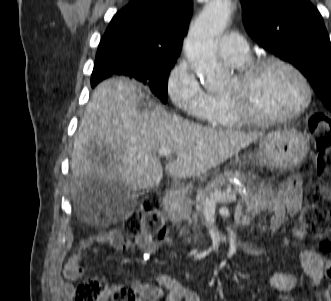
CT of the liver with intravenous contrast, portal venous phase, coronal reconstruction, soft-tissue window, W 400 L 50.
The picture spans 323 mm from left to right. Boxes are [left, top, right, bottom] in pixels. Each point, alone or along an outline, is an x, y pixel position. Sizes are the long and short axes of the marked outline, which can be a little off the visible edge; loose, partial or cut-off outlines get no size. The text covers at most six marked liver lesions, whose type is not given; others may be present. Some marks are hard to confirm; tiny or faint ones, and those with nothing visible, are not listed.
On this image: This plane shows at least two marked liver lesions. (1) Hypoattenuating mass lesion in the right lobe, at (104, 158). (2) Rounded hypoattenuating lesion, 20 by 17 mm, in the liver, abutting the liver capsule, outline 144,96 146,96 147,98 153,98 156,102 154,110 152,110 151,112 148,112 147,114 141,114 137,110 137,104 140,98 143,98. Lesion 1 measures about 40 HU against about 80 HU in the liver around it. It enhances only in part, measuring from about 5 to 65 HU.
Summary: Multiple liver lesions.